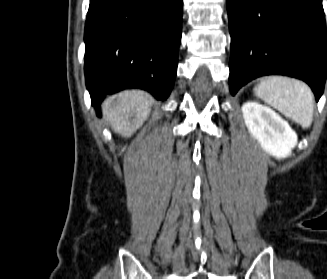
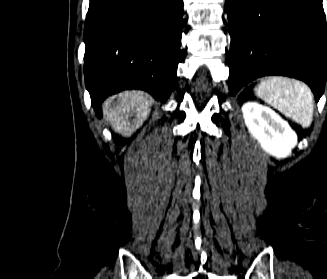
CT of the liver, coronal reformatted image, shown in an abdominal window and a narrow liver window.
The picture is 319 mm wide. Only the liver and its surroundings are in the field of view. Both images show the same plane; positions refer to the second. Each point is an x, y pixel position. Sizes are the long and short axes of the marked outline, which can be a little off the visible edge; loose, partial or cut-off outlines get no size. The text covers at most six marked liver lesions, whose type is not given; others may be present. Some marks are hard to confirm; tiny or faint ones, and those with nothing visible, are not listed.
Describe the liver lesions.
There is a round hypoattenuating focal lesion in the right hepatic lobe, measuring about 13 by 13 mm.
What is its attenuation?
It is hypoattenuating to the liver parenchyma by about 40 HU (65 versus 105 HU).
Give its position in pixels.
Location on the image: (132, 119).